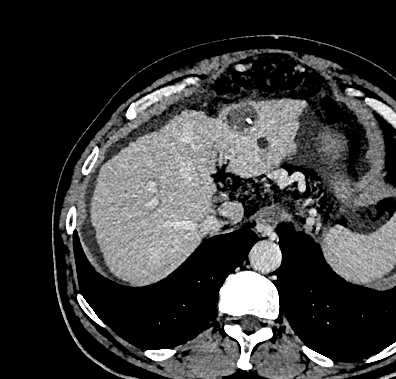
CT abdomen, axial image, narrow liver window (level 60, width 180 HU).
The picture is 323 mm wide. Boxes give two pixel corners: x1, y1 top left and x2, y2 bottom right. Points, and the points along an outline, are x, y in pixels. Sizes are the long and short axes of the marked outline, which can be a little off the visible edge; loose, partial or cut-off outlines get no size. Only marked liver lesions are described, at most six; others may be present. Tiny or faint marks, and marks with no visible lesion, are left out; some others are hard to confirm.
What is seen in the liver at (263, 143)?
Round hypoattenuating lesion in the liver. It is larger on the slices above. Its attenuation is about 10 HU; the adjacent liver is about 85 HU. It is well defined.
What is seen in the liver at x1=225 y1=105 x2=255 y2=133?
Round heterogeneous focal lesion in the liver, about 2.6 x 2.3 cm. A markedly hyperattenuating focus of over 500 HU lies within it at (248, 120).